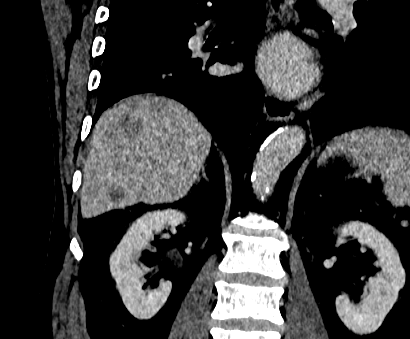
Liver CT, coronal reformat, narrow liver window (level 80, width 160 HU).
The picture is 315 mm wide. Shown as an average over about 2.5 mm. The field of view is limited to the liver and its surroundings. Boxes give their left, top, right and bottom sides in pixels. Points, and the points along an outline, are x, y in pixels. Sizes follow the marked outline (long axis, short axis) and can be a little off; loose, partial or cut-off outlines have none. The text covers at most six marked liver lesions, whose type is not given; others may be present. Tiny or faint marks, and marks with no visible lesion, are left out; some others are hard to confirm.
Description: Two marked liver lesions are seen on this plane. (1) 17 by 14 mm hypoattenuating lesion in the right liver lobe, within left=118, top=116, right=139, bottom=135. (2) Rounded hypoattenuating focal lesion, 13 by 12 mm, in the right hepatic lobe, within left=108, top=187, right=124, bottom=202. Lesion 1's attenuation is about 65 HU; the adjacent liver is about 85 HU.
IMPRESSION: Multiple liver lesions in the right lobe, up to 1.7 cm here.